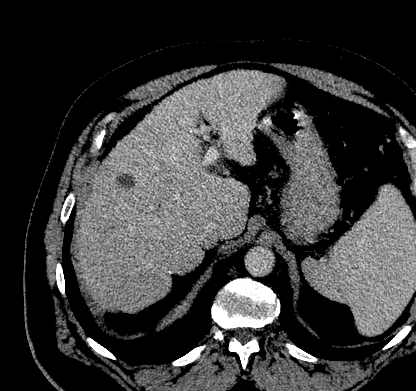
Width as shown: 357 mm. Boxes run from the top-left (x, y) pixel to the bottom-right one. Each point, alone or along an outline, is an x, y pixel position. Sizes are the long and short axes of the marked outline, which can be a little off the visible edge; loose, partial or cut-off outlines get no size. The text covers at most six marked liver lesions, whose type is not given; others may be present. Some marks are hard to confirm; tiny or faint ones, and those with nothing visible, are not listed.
Abdominal CT, axial image, liver window.
- Findings: This slice shows a hypoattenuating focal lesion in the right lobe, about 17 x 13 mm.
- Appearance: It measures about 15 HU against about 70 HU in the liver around it.
- Position: It lies within (116, 173) to (134, 188).
- Impression: Hypoattenuating focal lesion in the right lobe, 1.7 cm on this slice.